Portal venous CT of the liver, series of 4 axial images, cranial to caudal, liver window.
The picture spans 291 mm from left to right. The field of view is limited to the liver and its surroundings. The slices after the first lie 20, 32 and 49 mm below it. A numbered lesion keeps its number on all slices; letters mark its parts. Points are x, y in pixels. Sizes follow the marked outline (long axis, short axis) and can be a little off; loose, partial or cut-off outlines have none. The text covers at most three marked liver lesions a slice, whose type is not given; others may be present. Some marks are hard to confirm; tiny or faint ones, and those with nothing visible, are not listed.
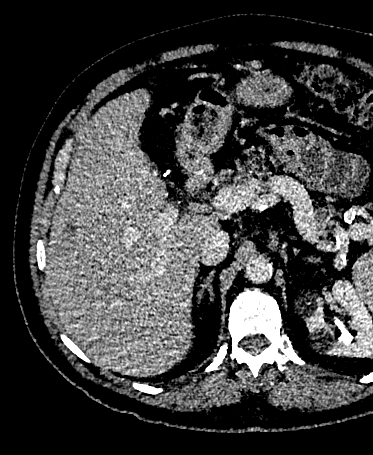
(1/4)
(1) Hypoattenuating lesion in the right hepatic lobe, about 0.9 cm. It is too small to characterize. It lies at (70, 229).
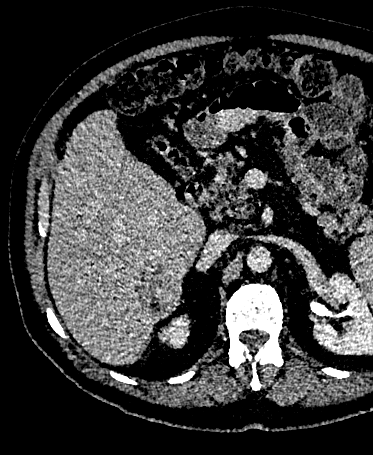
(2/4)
(2) Hypoattenuating mass lesion in the right liver lobe. Its attenuation is about 55 HU; the adjacent liver is about 75 HU. It enhances only in part, measuring from about 5 to 95 HU. It lies at (156, 292).
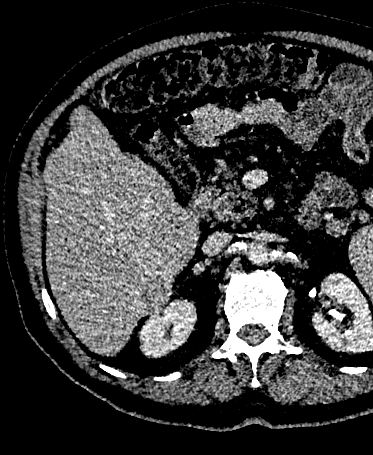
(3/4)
(2) A hypoattenuating lesion is seen in the right hepatic lobe. Its attenuation is about 60 HU; the adjacent liver is about 80 HU. Location on the image: (154, 295).
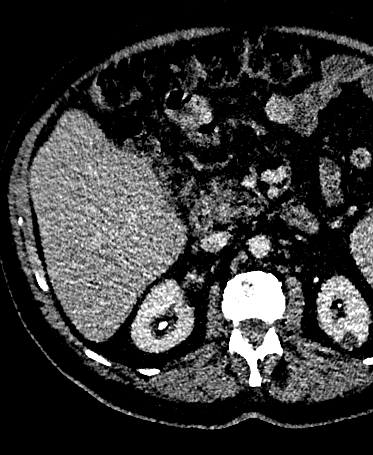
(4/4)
No focal liver lesion is marked on this slice. The liver measures about 70 HU.
Summary: The scan holds two marked liver lesions in the right lobe.